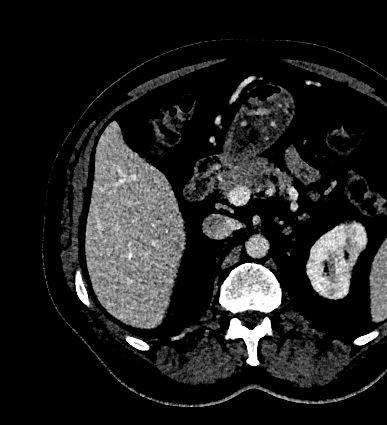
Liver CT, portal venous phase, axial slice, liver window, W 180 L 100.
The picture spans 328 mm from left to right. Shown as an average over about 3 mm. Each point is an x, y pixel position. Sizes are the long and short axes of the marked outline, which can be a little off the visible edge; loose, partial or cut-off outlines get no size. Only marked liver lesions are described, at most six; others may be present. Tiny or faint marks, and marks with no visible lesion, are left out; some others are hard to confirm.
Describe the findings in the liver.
A hypoattenuating lesion is seen in the right hepatic lobe. This slice passes near its lower end.
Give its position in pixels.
Position: (177, 245).